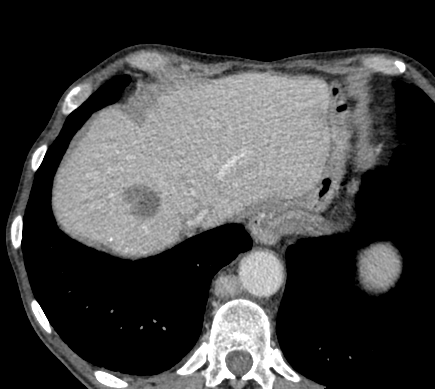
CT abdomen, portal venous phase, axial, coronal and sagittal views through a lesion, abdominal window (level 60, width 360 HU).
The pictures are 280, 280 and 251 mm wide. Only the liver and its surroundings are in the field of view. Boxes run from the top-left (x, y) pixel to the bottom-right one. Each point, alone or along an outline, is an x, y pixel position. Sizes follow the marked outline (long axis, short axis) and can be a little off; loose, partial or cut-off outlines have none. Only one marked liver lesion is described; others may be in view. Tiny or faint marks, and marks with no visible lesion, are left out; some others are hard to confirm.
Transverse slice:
There is a poorly enhancing, hypoattenuating lesion in the liver, measuring about 25 by 20 mm. Its attenuation is about 50 HU; the adjacent liver is about 120 HU. It is well circumscribed. Its bounding box is (124, 185) to (159, 218).
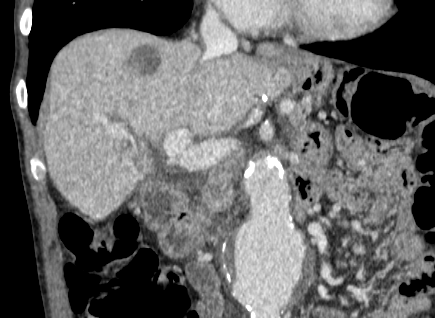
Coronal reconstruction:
24 by 20 mm. Location on the image: (124, 43) to (160, 77).
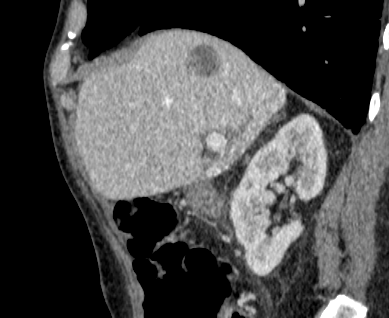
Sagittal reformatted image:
23 by 22 mm. Its bounding box is (186, 43) to (218, 77).
Impression: The lesion spans 24 mm transverse, 22 mm anteroposterior and 22 mm craniocaudal, volume about 5.8 mL.